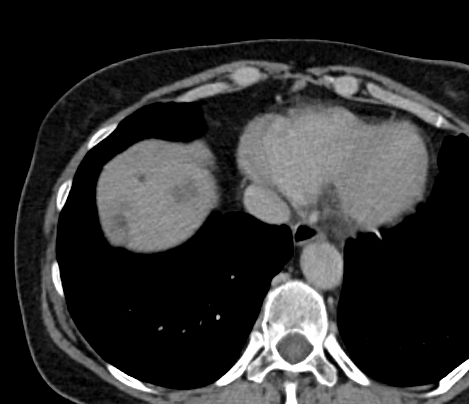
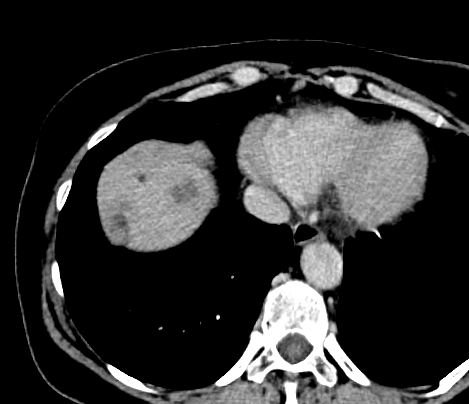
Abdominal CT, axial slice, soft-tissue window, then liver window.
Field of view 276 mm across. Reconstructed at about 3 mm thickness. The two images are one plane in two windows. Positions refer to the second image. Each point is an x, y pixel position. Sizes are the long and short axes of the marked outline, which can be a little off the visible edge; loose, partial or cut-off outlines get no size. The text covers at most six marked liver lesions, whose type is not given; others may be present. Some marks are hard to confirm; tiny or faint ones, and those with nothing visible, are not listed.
{"findings": "Three focal liver lesions are marked on this slice. (1) Hypoattenuating lesion, in the right lobe, at (120, 211). (2) 17 by 14 mm hypoattenuating focal lesion in the right lobe, at (185, 192). (3) 6 mm hypoattenuating lesion in the right hepatic lobe, at (141, 177). At this size, lesion 3 is too small to characterize.", "appearance": "Lesion 1's attenuation is about 50 HU; the adjacent liver is about 75 HU.", "impression": "Three liver lesions in the right lobe on this slice. All are hypoattenuating to the liver."}